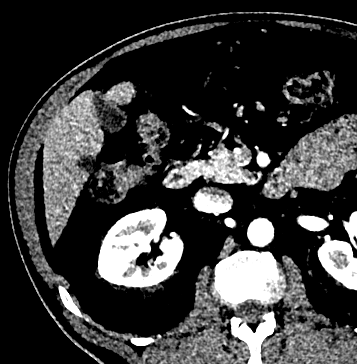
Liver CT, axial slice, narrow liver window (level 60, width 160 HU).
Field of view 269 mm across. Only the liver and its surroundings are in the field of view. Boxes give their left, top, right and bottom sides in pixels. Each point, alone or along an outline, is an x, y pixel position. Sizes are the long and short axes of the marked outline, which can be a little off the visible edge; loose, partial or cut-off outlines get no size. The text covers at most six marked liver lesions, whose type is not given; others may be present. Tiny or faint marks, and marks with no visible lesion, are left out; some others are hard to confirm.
FINDINGS: Rounded hypoattenuating lesion in the right liver lobe, subcapsular, about 11 by 11 mm. Its attenuation is about -5 HU; the adjacent liver is about 70 HU. Its bounding box is left=78, top=156, right=91, bottom=169.
IMPRESSION: Rounded hypoattenuating lesion in the right liver lobe, 1.1 cm on this slice.